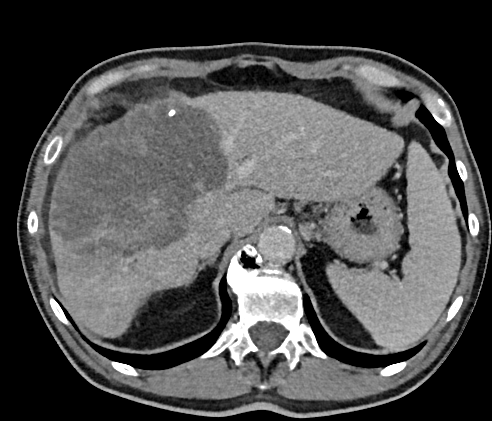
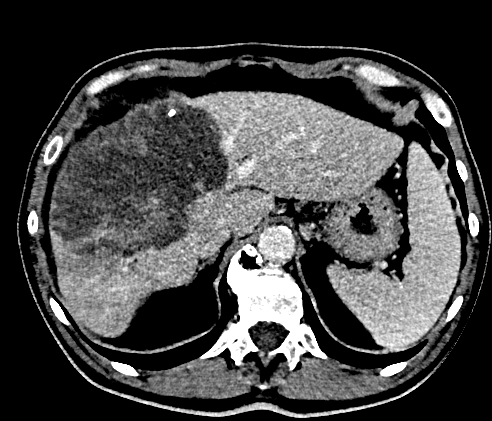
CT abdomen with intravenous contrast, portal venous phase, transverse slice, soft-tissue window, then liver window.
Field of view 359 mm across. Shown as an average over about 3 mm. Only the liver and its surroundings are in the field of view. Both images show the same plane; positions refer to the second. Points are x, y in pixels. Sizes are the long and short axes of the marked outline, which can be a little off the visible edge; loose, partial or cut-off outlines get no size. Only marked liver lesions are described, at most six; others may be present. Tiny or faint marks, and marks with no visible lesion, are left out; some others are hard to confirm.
FINDINGS: There is an ovoid hypoattenuating lesion mainly in the right lobe, measuring about 142 by 97 mm. It is hypoattenuating to the liver parenchyma by about 50 HU (35 versus 85 HU). It contains markedly hyperattenuating material (over 500 HU).
Conclusion: Ovoid hypoattenuating lesion mainly in the right lobe, up to 14.2 cm here.